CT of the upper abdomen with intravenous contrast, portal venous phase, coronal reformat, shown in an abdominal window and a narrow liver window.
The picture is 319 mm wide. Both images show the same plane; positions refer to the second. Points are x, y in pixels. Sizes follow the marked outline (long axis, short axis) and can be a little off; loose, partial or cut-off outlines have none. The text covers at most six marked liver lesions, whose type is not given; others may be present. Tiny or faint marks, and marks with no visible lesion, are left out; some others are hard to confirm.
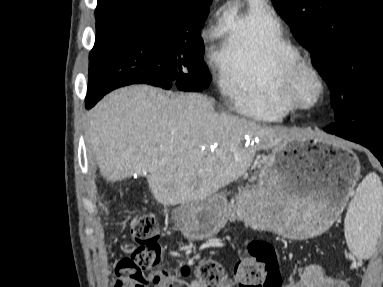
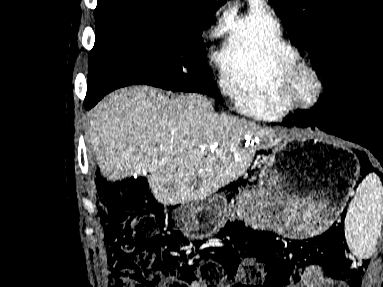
Description: Two focal liver lesions are marked on this plane. (1) 1.4 x 1.3 cm hypoattenuating lesion in the liver, at (169, 188). (2) Rounded hypoattenuating lesion, 1.1 x 1.0 cm, in the liver, at (196, 181). Lesion 1 measures about 75 HU against about 95 HU in the liver around it.
Conclusion: Two liver lesions, the largest 1.4 cm on this plane.